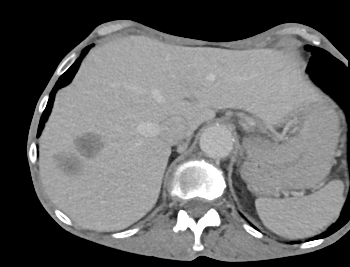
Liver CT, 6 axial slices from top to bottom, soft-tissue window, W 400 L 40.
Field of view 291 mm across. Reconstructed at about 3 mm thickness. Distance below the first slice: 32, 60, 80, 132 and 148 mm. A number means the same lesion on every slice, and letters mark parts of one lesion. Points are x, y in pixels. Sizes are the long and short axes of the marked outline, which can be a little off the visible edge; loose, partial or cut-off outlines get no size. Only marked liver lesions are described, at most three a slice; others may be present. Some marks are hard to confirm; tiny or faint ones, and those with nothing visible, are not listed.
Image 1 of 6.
(1) Hypoattenuating mass lesion in the right liver lobe, about 4.4 x 2.3 cm overall. It is hypoattenuating to the liver parenchyma by about 45 HU (50 versus 95 HU). It may consist of adjoining lesions.
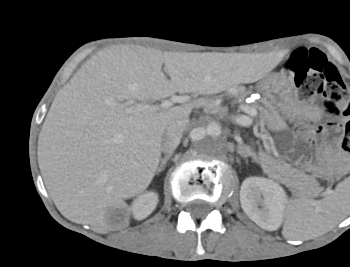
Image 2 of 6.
(2) This slice shows a hypoattenuating lesion in the right hepatic lobe, toward the back, about 2.1 x 2.0 cm. It measures about 45 HU against about 90 HU in the liver around it.
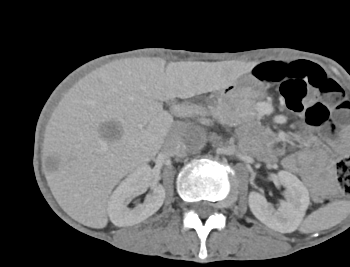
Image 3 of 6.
Two focal liver lesions are marked on this slice. (3) 2.1 x 2.0 cm round hypoattenuating lesion in the right lobe, at (111, 131). (4) Rounded hypoattenuating lesion, in the right hepatic lobe, at (52, 163). It is larger on the slices below. Lesion 3 is hypoattenuating to the liver parenchyma by about 45 HU (50 versus 95 HU).
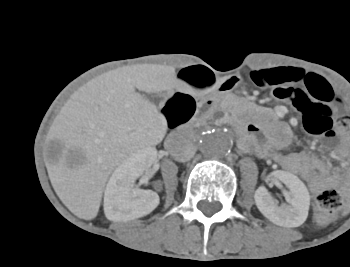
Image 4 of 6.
(4) This slice shows an ovoid hypoattenuating mass lesion in the right lobe, about 3.8 x 2.2 cm. It measures about 60 HU against about 100 HU in the liver around it.
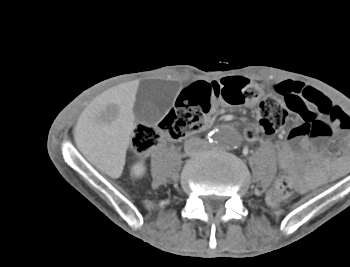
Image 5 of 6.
(5) Ovoid hypoattenuating lesion in the right liver lobe, about 2.0 x 1.3 cm. It is hypoattenuating to the liver parenchyma by about 40 HU (65 versus 105 HU).
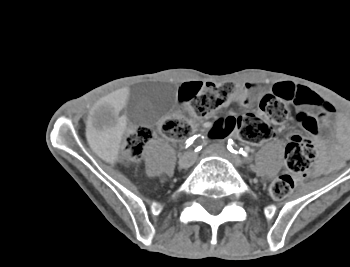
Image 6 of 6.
(5) A round hypoattenuating lesion is seen in the right lobe; it measures about 2.4 x 2.2 cm on this slice. It is hypoattenuating to the liver parenchyma by about 50 HU (50 versus 100 HU).
IMPRESSION: Five marked liver lesions are seen on these slices in the right lobe. The largest spans 43 mm transverse, 42 mm anteroposterior and 32 mm craniocaudal, volume about 19 mL.